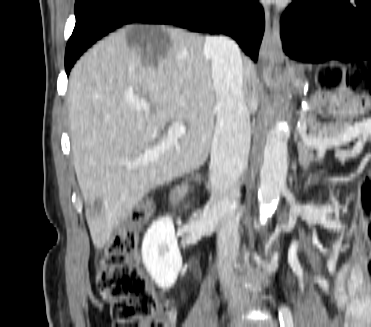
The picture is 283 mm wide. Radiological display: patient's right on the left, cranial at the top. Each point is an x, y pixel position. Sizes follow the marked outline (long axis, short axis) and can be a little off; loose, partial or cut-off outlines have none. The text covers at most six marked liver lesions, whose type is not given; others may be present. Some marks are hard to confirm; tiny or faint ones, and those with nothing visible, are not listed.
CT abdomen with intravenous contrast, portal venous phase, coronal reconstruction, soft-tissue window.
On this image: This plane shows two marked liver lesions. (1) 37 by 32 mm round hypoattenuating mass lesion in the right liver lobe, abutting the liver capsule, at (152, 44). (2) Hypoattenuating lesion, 16 by 13 mm, in the right lobe, at (96, 208). Lesion 1 measures about 40 HU against about 120 HU in the liver around it. Its margin is well defined.
Impression: Multiple liver lesions in the right lobe, up to 3.7 cm here.